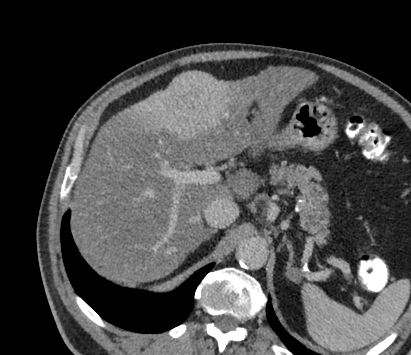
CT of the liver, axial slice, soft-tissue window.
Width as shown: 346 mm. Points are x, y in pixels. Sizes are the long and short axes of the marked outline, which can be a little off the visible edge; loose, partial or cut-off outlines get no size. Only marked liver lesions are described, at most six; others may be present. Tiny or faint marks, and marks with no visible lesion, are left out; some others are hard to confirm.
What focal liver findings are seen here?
A lesion is seen in the left lobe.
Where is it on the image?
Position: (193, 95).